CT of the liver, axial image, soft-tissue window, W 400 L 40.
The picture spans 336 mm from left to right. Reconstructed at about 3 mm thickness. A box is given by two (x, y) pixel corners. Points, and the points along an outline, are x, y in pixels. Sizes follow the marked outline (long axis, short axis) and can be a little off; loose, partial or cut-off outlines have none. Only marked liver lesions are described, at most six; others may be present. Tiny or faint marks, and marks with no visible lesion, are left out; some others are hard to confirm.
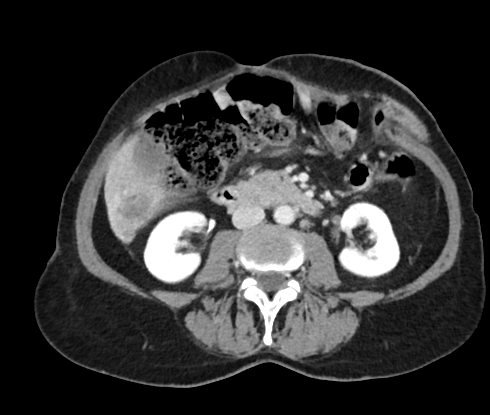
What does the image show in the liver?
This slice shows a hypoattenuating lesion in the right lobe, subcapsular.
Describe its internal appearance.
It measures about 85 HU against about 110 HU in the liver around it. Its attenuation is heterogeneous, from about 55 to 115 HU.
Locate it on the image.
Position: (135, 210).